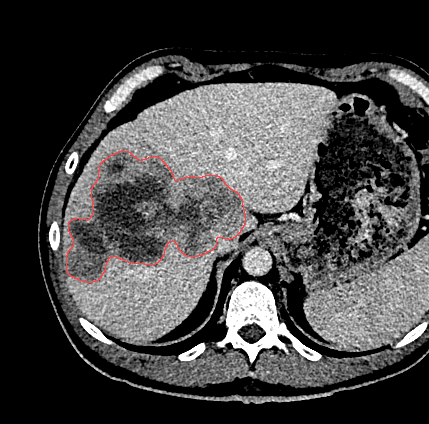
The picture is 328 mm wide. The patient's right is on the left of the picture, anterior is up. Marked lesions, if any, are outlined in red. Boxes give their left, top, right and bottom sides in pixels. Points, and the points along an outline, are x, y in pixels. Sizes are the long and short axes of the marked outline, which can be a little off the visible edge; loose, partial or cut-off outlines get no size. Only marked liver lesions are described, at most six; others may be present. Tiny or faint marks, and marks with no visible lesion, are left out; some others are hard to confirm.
Portal venous CT of the liver, transverse slice, narrow liver window (level 70, width 160 HU).
- Findings: This slice shows a hypoattenuating lesion mainly in the right lobe, about 144 by 88 mm overall.
- Appearance: Its attenuation is about 45 HU; the adjacent liver is about 90 HU. It is partially enhancing, ranging from about 10 to 80 HU. Its outline is notched, as when neighboring lesions touch.
- Impression: Hypoattenuating lesion mainly in the right lobe, up to 14.4 cm here.